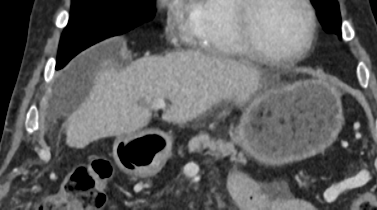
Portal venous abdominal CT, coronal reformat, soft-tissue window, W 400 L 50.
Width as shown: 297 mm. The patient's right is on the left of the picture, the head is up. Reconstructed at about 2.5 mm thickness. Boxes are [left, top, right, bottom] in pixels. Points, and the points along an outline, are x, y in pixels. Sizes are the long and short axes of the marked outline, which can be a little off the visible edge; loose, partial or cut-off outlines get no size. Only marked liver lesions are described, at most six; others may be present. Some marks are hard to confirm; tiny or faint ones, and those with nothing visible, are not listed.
- Findings: A hypoattenuating, poorly enhancing focal lesion is seen in the liver; it measures about 1.0 x 0.8 cm on this plane.
- Appearance: Its attenuation is about 55 HU; the adjacent liver is about 95 HU.
- Position: Its outline runs through 139,98 144,98 146,100 147,106 137,106 136,100.
- Impression: Hypoattenuating, poorly enhancing focal lesion, 1.0 cm, in the liver.